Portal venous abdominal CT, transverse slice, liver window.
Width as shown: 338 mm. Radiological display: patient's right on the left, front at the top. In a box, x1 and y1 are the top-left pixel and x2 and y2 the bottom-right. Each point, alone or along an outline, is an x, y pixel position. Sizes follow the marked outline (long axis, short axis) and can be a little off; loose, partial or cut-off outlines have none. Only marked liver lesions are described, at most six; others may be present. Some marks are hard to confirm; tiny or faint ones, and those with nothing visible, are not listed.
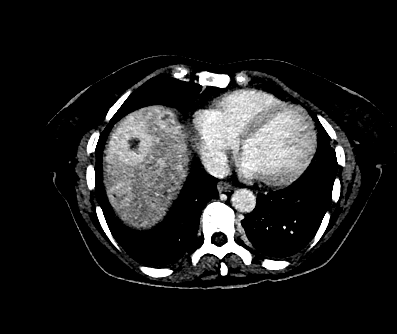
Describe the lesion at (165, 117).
Hypoattenuating lesion in the liver.
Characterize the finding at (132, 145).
Lesion with heterogeneous enhancement in the right hepatic lobe. It is partially enhancing, ranging from about 35 to 135 HU.